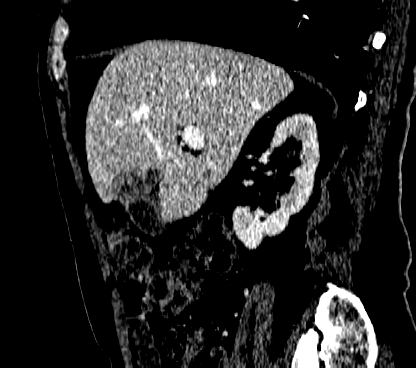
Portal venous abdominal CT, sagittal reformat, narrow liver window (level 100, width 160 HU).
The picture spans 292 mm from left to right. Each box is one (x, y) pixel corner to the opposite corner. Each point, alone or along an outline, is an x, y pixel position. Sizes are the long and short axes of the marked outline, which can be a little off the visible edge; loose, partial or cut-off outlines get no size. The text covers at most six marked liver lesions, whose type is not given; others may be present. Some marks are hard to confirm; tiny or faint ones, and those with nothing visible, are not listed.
{"findings": "Two marked liver lesions are seen on this plane. (1) Hypoattenuating focal lesion, 28 x 23 mm, in the liver, within (112, 169) to (151, 202). (2) Hypoattenuating focal lesion, 4 mm, in the right liver lobe, within (205, 172) to (209, 175). At this size, lesion 2 is too small to characterize.", "appearance": "Lesion 1 measures about 65 HU against about 110 HU in the liver around it.", "impression": "Two liver lesions, the largest 2.8 cm on this plane."}